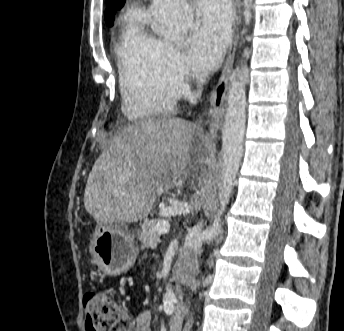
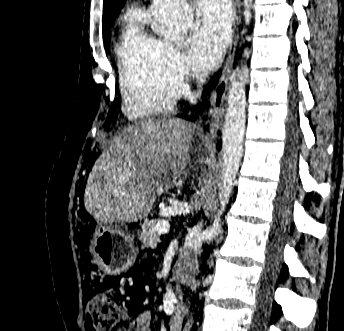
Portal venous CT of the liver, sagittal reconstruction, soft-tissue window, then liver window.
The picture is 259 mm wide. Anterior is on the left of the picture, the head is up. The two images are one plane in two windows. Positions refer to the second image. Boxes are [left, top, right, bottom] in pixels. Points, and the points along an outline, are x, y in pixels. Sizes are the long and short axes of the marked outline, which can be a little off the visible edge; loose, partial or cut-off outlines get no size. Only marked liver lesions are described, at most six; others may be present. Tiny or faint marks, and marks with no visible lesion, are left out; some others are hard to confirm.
Description: Hypoattenuating focal lesion in the liver. It is hypoattenuating to the liver parenchyma by about 25 HU (40 versus 65 HU). Position: (166, 177).
IMPRESSION: Hypoattenuating focal lesion in the liver.